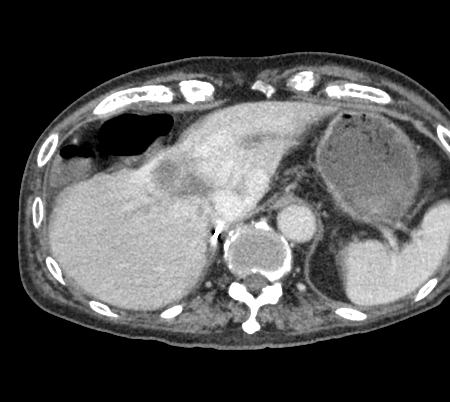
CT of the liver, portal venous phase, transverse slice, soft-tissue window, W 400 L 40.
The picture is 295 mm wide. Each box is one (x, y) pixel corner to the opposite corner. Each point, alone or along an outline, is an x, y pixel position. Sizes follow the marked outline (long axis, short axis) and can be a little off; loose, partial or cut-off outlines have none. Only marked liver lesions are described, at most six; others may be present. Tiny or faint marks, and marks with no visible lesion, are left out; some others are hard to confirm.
FINDINGS: Heterogeneously enhancing lesion in the liver, about 74 x 55 mm. Its values run from about 65 to 200 HU. Its edge follows 205,132 222,132 229,135 236,142 240,155 255,161 264,172 265,189 262,196 245,213 237,217 219,218 205,208 193,207 180,197 172,196 161,189 155,181 154,170 160,162 187,156 191,142.
Impression: Heterogeneously enhancing lesion in the liver, up to 7.4 cm here.